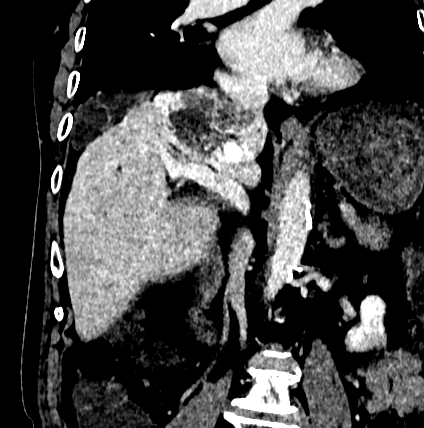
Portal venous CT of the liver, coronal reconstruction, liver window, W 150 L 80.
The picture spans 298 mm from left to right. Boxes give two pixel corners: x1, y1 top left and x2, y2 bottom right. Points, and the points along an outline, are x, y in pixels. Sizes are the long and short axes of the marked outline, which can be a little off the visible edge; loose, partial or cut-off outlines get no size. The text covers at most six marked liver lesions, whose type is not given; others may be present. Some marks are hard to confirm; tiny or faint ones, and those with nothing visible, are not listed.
Two marked liver lesions are seen on this plane. (1) Large lobulated heterogeneous mass lesion, in the liver, subcapsular, at (199, 118). (2) Hypoattenuating lesion, 4 mm, in the right liver lobe, within x1=117 y1=165 x2=121 y2=170. Lesion 2 is too small to characterize. Lesion 1's outline is notched, as when neighboring lesions touch.